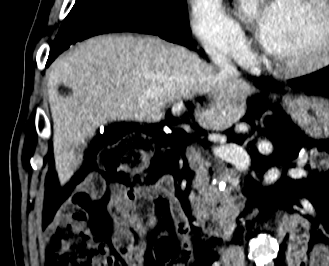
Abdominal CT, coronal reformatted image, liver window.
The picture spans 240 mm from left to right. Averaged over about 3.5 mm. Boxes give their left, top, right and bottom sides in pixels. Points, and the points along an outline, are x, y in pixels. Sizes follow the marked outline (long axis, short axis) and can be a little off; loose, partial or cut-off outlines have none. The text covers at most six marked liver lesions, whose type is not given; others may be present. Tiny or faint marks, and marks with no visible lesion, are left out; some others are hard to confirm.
On this image: Hypoattenuating lesion in the right lobe, about 1.2 x 0.9 cm. It measures about 15 HU against about 80 HU in the liver around it. It is well defined. It lies within left=57, top=84, right=72, bottom=96.
Impression: Hypoattenuating lesion in the right lobe, up to 1.2 cm here.